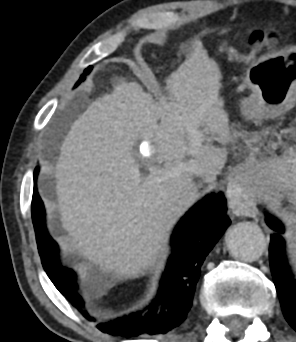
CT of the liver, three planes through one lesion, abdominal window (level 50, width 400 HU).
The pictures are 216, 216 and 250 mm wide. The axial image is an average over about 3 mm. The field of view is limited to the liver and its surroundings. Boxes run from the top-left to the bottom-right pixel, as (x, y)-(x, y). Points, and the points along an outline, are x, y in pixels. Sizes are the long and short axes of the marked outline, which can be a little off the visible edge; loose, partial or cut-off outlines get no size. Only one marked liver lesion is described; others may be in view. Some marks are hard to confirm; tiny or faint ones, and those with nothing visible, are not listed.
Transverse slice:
A rounded heterogeneous lesion is seen in the liver; it measures about 2.1 x 1.9 cm on this slice. It contains markedly hyperattenuating material (over 300 HU) at (144, 146). It lies within (132, 139)-(157, 167).
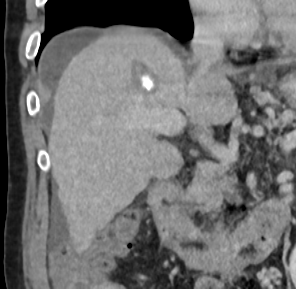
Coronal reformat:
2.9 x 1.6 cm. Location on the image: (132, 60)-(158, 93).
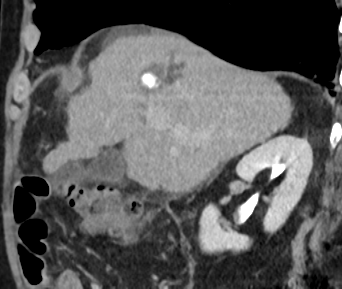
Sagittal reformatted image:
2.6 x 1.8 cm. Its bounding box is (139, 63)-(167, 93).
IMPRESSION: The lesion is 2.0 x 2.2 x 2.5 cm in extent (transverse x anteroposterior x craniocaudal), about 4.8 mL.